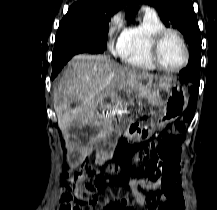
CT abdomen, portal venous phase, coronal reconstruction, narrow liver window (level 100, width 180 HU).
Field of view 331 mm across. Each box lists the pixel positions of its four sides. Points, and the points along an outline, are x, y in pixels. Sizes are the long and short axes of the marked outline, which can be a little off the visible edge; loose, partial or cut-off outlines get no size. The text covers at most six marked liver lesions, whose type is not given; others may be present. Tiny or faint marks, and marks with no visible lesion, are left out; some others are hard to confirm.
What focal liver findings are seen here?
There are eight marked areas on this plane; they are parts of two liver lesions. (1a) Large hypoattenuating part, in the liver, at (81, 134). (1b) Large lobulated hypoattenuating part in the left liver lobe, at (136, 104). (1c) Hypoattenuating part, 2.2 x 1.8 cm, in the right lobe, outline (74, 150) (77, 150) (79, 151) (80, 152) (81, 157) (77, 161) (77, 162) (74, 162) (73, 163) (72, 162) (70, 162) (69, 160) (69, 154) (70, 152). (1d) Hypoattenuating part in the right liver lobe, at (74, 103). (1e) Hypoattenuating part, in the liver, at (107, 100). (1f) Hypoattenuating part, 1.6 x 1.0 cm, in the left liver lobe, outline (139, 79) (147, 79) (148, 80) (148, 82) (146, 84) (142, 84) (140, 82) (139, 82) (138, 80).
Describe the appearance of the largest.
Part 1a measures about 70 HU against about 100 HU in the liver around it. Its outline is notched, as when neighboring lesions touch.